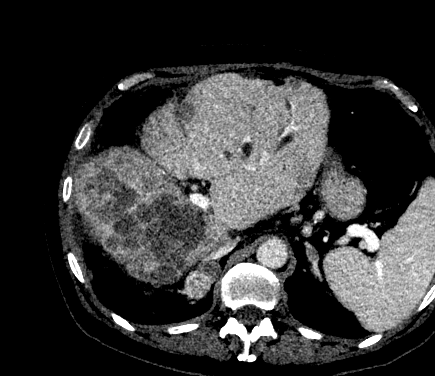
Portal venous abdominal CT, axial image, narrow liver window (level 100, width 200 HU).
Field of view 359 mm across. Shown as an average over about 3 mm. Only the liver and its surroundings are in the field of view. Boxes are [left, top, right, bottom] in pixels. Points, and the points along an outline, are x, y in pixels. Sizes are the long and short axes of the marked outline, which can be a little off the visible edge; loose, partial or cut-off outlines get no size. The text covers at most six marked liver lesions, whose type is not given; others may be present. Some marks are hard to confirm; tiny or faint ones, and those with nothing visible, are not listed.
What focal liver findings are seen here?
There are at least four marked areas on this slice; they are parts of at least three liver lesions. (1a) Hypoattenuating part mostly in the right hepatic lobe, 113 by 74 mm overall, within [83, 168, 208, 284]. (2) 16 by 15 mm hypoattenuating lesion in the left liver lobe, within [176, 103, 194, 121]. (3) Hypoattenuating focal lesion, 12 by 9 mm, in the left liver lobe, subcapsular, within [288, 77, 301, 87]. (1b) Hypoattenuating part, in the right lobe, at (120, 160).
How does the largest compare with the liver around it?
Part 1a measures about 60 HU against about 100 HU in the liver around it. It is partially enhancing, ranging from about 35 to 100 HU. Its outline is notched, as when neighboring lesions touch.